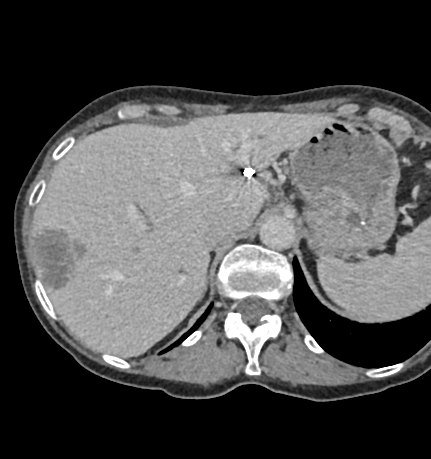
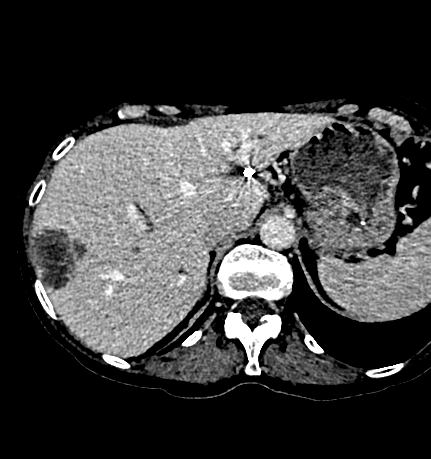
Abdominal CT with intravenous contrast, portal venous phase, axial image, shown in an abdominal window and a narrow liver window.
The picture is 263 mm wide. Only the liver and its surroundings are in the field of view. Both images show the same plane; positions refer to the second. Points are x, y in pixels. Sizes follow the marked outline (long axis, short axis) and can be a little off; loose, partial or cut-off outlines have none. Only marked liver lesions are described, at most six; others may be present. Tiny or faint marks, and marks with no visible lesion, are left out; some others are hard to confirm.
FINDINGS: There is a round hypoattenuating, poorly enhancing lesion in the right liver lobe, measuring about 37 by 32 mm. It is hypoattenuating to the liver parenchyma by about 55 HU (45 versus 100 HU).
Summary: Round hypoattenuating, poorly enhancing lesion in the right liver lobe, 3.7 cm on this slice.